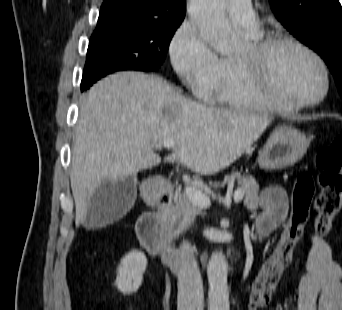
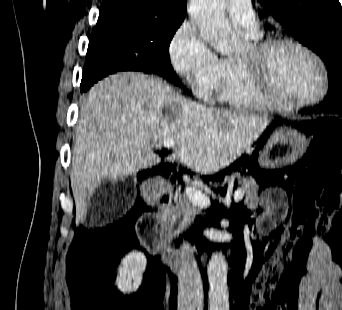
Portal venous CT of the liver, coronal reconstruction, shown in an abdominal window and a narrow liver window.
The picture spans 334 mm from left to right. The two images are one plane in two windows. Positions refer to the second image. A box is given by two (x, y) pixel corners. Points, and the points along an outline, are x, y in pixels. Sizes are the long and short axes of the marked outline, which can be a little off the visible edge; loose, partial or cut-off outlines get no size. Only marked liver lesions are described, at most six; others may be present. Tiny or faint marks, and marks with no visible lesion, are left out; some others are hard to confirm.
FINDINGS: This plane shows at least two marked liver lesions. (1) Hypoattenuating lesion, 26 by 21 mm, in the liver, within (159, 101)-(181, 122). (2) Hypoattenuating focal lesion, 16 by 14 mm, in the left lobe, within (218, 117)-(232, 131). Lesion 1's attenuation is about 65 HU; the adjacent liver is about 95 HU.
Conclusion: Multiple liver lesions, up to 2.6 cm here.